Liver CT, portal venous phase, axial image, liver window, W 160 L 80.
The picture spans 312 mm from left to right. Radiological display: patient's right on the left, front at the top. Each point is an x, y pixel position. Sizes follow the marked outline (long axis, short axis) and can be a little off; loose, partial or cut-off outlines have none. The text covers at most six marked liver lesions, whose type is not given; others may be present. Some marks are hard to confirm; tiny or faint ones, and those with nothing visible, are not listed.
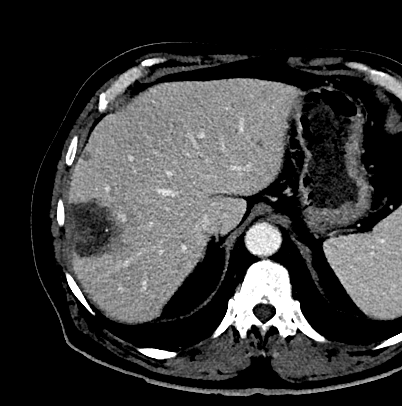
On this image: At least two marked liver lesions are seen on this slice. (1) Rounded hypoattenuating, poorly enhancing mass, 45 by 40 mm, in the right lobe, at (91, 229). (2) 4 mm hypoattenuating lesion in the left liver lobe, at (259, 143). At this size, lesion 2 is too small to characterize. Lesion 1 is hypoattenuating to the liver parenchyma by about 55 HU (35 versus 90 HU).
Conclusion: Multiple liver lesions in both lobes, up to 4.5 cm here.